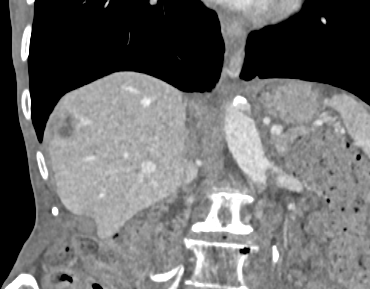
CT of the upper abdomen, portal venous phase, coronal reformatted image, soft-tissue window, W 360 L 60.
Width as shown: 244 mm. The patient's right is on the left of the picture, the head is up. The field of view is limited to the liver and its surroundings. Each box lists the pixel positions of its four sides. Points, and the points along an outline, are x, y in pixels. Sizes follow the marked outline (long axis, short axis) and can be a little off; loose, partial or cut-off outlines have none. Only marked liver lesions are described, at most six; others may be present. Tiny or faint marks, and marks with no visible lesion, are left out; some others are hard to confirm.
On this image: There is a hypoattenuating, poorly enhancing focal lesion in the right hepatic lobe, measuring about 16 by 11 mm. It is hypoattenuating to the liver parenchyma by about 70 HU (45 versus 115 HU). It is well circumscribed. Its bounding box is left=57, top=115, right=73, bottom=137.
IMPRESSION: Hypoattenuating, poorly enhancing focal lesion, 1.6 cm, in the right hepatic lobe.